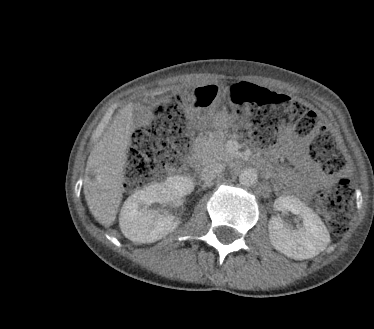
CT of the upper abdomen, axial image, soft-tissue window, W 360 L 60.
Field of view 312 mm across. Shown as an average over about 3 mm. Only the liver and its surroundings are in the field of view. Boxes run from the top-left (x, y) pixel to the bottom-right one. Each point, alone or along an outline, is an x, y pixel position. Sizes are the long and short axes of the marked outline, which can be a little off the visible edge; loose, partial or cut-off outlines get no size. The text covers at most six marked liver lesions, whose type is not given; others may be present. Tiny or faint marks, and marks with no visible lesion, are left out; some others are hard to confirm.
- Findings: A hypoattenuating focal lesion is seen in the right liver lobe; it measures about 0.8 cm on this slice. At this size it is too small to characterize.
- Position: Its bounding box is (88, 171) to (95, 180).
- Impression: Hypoattenuating focal lesion, 8 mm, in the right liver lobe.